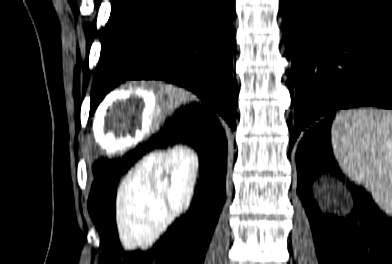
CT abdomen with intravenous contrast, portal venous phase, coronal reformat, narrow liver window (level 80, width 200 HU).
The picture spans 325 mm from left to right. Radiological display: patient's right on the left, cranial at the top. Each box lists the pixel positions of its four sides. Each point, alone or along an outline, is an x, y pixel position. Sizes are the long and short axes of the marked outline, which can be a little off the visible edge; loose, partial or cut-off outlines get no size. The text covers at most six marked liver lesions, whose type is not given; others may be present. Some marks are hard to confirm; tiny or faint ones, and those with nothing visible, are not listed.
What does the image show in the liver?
This plane shows a large lesion in the right lobe.
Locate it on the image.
Location on the image: (119, 123).